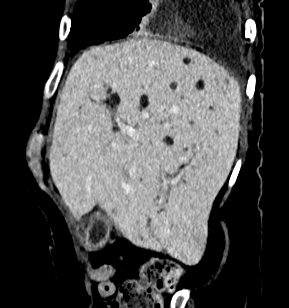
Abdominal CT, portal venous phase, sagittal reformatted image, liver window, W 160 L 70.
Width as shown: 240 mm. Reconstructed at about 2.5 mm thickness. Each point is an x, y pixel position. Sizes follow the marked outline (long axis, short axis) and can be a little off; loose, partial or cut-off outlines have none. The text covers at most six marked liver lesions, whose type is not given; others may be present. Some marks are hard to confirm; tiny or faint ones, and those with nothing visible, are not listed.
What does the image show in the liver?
At least seven marked liver lesions are seen on this plane. (1) 1.3 x 0.8 cm hypoattenuating focal lesion in the right hepatic lobe, at (143, 103). (2) Hypoattenuating lesion, 0.9 cm, in the right hepatic lobe, at (168, 141). (3) 0.8 cm hypoattenuating lesion in the right lobe, toward the back, at (200, 84). (4) 0.6 cm hypoattenuating lesion in the right liver lobe, at (186, 61). (5) Hypoattenuating lesion, 0.6 cm, in the right liver lobe, at (173, 85). (6) 0.3 cm hypoattenuating lesion in the right hepatic lobe, posteriorly, at (211, 108). Lesions 4, 5 and 6 are too small to characterize.
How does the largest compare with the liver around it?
Lesion 1 is hypoattenuating to the liver parenchyma by about 90 HU (10 versus 100 HU). It is well circumscribed.